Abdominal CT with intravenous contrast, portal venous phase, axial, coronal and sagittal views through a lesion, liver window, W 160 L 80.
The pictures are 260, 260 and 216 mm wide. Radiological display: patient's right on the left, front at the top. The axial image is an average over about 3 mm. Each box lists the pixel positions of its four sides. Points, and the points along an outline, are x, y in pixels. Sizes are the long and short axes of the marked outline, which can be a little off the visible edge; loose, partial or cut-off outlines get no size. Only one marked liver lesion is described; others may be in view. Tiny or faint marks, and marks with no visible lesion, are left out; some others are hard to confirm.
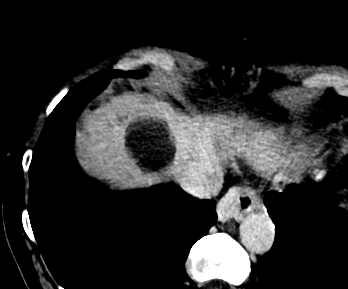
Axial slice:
A hypoattenuating focal lesion is seen in the liver; it measures about 44 by 36 mm on this slice. Its attenuation is about 10 HU; the adjacent liver is about 95 HU. Its bounding box is left=126, top=117, right=174, bottom=171.
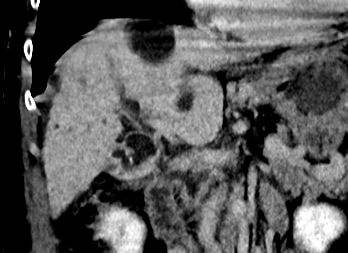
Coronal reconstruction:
41 by 32 mm. Location on the image: left=126, top=20, right=173, bottom=65.
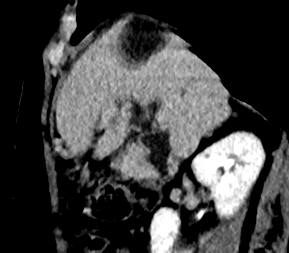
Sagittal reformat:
42 by 32 mm. It lies within left=117, top=15, right=165, bottom=69.
Conclusion: The lesion spans 37 mm transverse, 43 mm anteroposterior and 43 mm craniocaudal, volume about 32 mL.